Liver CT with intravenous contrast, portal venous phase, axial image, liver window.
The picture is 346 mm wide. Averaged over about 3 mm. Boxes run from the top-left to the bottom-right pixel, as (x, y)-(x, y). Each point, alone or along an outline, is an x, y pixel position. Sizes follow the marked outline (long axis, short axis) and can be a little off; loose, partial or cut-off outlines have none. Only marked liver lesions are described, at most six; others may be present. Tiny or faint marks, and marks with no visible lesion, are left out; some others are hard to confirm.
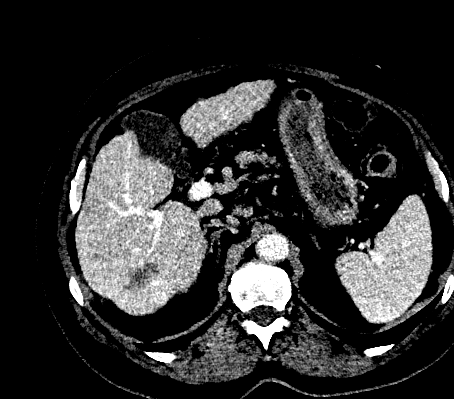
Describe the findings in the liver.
This slice shows a poorly enhancing, hypoattenuating lesion in the right liver lobe, toward the back. This slice passes near its lower end.
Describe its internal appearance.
It measures about 55 HU against about 110 HU in the liver around it.
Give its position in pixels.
Position: (141, 275).